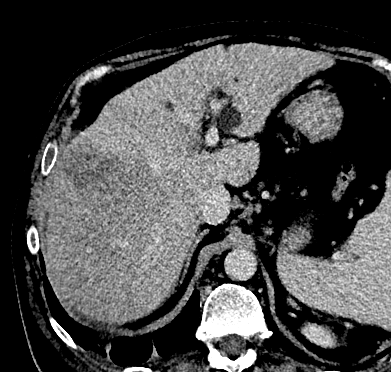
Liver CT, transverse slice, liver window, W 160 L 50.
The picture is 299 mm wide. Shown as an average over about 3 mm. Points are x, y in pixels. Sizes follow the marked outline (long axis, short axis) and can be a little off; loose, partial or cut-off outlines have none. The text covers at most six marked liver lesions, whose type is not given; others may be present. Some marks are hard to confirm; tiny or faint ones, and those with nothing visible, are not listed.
FINDINGS: Four focal liver lesions are marked on this slice. (1) Large slightly hypoattenuating lesion, mostly in the right hepatic lobe, at (105, 179). (2) 20 by 17 mm rounded hypoattenuating lesion in the left lobe, at (230, 118). (3) 8 by 6 mm hypoattenuating lesion in the left lobe, at (169, 106). (4) Hypoattenuating lesion, 3 mm, in the left lobe, at (235, 79). At this size, lesion 4 is too small to characterize. Lesion 1's attenuation is about 45 HU; the adjacent liver is about 60 HU.
IMPRESSION: Four liver lesions in both lobes on this slice. All are hypoattenuating to the liver.